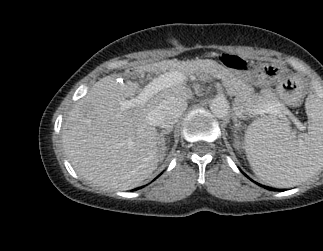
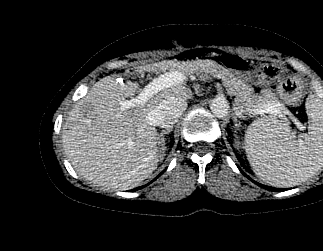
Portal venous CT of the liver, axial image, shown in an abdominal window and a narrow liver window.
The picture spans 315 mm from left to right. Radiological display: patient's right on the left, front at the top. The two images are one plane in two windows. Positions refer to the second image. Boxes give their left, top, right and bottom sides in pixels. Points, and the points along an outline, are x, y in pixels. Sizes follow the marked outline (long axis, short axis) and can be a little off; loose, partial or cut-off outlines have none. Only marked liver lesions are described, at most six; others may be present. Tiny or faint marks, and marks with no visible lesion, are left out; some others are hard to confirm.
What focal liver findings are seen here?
There is a round hypoattenuating lesion in the right hepatic lobe, measuring about 1.6 x 1.5 cm.
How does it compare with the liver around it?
It is hypoattenuating to the liver parenchyma by about 20 HU (85 versus 105 HU).
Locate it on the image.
Outline: (83, 102) (89, 102) (93, 106) (93, 112) (88, 117) (84, 117) (80, 113) (79, 106).